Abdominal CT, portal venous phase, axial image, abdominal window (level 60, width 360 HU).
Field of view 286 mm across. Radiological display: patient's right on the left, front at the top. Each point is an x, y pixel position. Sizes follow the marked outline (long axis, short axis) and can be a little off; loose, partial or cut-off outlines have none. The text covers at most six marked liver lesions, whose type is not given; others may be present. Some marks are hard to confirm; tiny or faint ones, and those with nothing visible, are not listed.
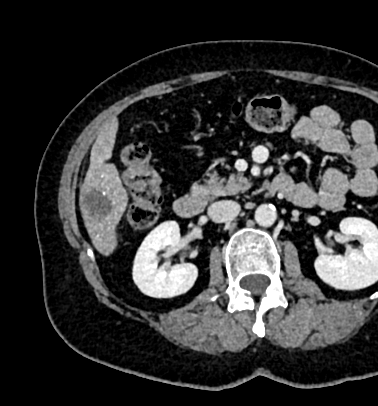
{"findings": "Poorly enhancing, hypoattenuating lesion in the right hepatic lobe. This slice passes near its upper end.", "appearance": "It measures about 35 HU against about 100 HU in the liver around it.", "position": "(99, 204).", "impression": "Poorly enhancing, hypoattenuating lesion in the right hepatic lobe on this slice."}